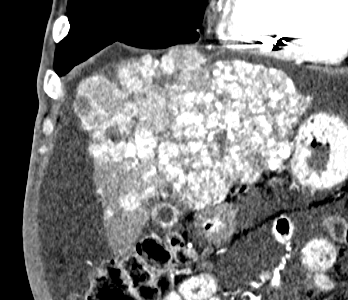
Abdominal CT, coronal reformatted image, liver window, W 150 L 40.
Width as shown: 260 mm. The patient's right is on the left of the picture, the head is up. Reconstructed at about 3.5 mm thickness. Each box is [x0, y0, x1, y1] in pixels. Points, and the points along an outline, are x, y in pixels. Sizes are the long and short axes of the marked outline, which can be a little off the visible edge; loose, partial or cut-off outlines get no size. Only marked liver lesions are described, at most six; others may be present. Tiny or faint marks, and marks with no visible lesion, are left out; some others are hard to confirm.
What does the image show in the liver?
This plane shows two marked liver lesions. (1) Large hyperattenuating mass lesion mostly in the left hepatic lobe, at (185, 131). (2) Hyperattenuating focal lesion in the right hepatic lobe, at (109, 212).
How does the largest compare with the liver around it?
Lesion 1 measures about 80 HU against about 35 HU in the liver around it. Its attenuation is heterogeneous.